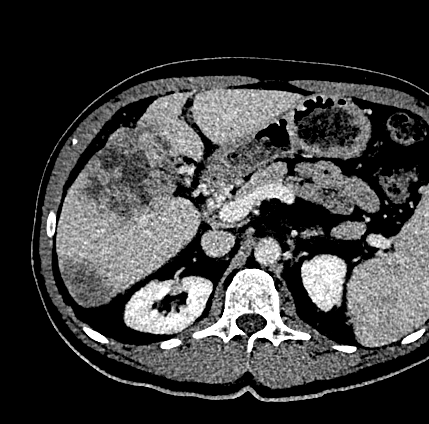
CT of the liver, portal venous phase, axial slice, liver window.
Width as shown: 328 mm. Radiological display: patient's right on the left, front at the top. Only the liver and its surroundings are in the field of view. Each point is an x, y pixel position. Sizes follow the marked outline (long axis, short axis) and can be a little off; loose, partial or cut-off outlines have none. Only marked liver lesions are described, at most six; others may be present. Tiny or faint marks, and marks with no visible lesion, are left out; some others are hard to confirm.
- Findings: This slice shows two marked liver lesions. (1) Hypoattenuating lesion, 82 by 64 mm, mostly in the right hepatic lobe, subcapsular, at (126, 177). (2) Ovoid poorly enhancing, hypoattenuating lesion, 44 by 29 mm, in the right hepatic lobe, posteriorly, abutting the liver capsule, at (88, 286).
- Appearance: Lesion 1's attenuation is about 55 HU; the adjacent liver is about 90 HU. It enhances only in part, measuring from about 20 to 85 HU.
- Impression: Multiple liver lesions in the right lobe, up to 8.2 cm here.